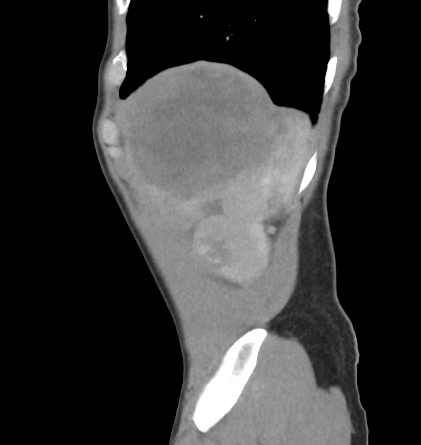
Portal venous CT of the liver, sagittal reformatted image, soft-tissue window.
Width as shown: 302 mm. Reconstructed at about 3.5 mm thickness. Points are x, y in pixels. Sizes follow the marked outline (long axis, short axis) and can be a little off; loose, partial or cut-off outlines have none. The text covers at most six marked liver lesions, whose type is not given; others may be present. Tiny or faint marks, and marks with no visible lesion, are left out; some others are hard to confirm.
{"findings": "This plane shows four marked areas, which belong to three liver lesions. (1a) Large poorly enhancing, hypoattenuating part in the right hepatic lobe, subcapsular, at (201, 129). (2) Oval mass, 32 x 24 mm, in the right hepatic lobe, at (216, 254). (1b) 15 x 12 mm hypoattenuating, poorly enhancing part in the right hepatic lobe, at (209, 208). (3) Lesion in the right lobe, at (273, 201). Only its margin lies in this plane.", "appearance": "Part 1a measures about 45 HU against about 85 HU in the liver around it.", "impression": "Multiple liver lesions in the right lobe."}